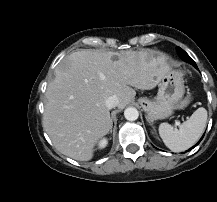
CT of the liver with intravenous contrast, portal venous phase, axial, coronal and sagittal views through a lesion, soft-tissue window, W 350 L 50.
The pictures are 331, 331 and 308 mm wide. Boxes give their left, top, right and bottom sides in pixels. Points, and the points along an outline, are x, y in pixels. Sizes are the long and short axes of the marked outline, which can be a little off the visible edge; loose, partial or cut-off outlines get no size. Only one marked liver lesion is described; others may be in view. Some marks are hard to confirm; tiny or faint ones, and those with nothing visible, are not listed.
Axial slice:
There is an oval hypoattenuating lesion in the left liver lobe, measuring about 2.4 x 1.4 cm. Its attenuation is about 65 HU; the adjacent liver is about 95 HU. Location on the image: left=144, top=52, right=158, bottom=62.
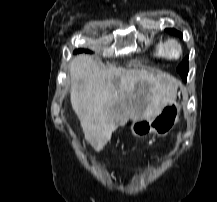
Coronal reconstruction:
Position: (149, 72).
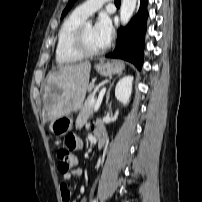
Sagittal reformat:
It lies at (57, 72).
Conclusion: Oval hypoattenuating lesion in the left liver lobe.